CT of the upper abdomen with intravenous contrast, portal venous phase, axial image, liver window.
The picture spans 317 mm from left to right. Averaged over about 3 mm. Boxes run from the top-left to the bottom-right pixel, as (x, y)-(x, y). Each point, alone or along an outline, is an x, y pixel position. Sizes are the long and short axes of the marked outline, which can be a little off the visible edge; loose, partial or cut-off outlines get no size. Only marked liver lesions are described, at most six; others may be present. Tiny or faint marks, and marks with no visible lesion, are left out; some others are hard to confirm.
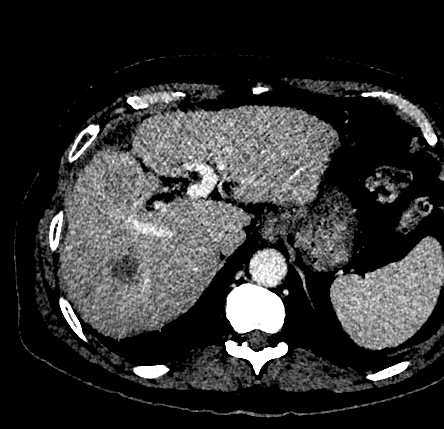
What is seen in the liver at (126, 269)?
Rounded hypoattenuating, poorly enhancing focal lesion in the right lobe. It is larger on the slices below. It measures about 45 HU against about 85 HU in the liver around it.
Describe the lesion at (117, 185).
Slightly hypoattenuating focal lesion in the right lobe. Its attenuation is about 75 HU; the adjacent liver is about 90 HU.